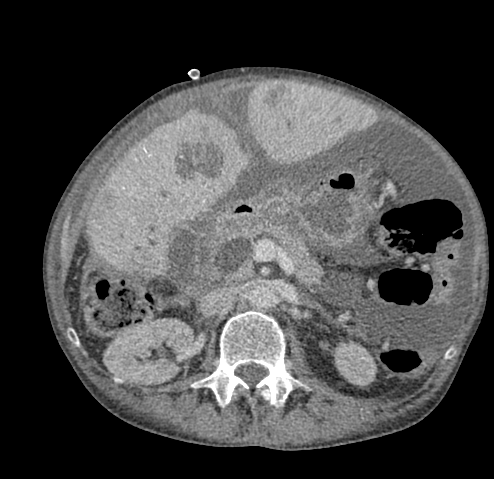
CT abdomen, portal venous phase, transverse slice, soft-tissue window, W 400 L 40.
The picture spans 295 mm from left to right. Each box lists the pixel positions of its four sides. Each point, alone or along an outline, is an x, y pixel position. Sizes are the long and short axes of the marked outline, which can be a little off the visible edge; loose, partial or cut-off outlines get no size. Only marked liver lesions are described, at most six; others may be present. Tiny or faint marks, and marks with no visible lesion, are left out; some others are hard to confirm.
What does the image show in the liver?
This slice shows four marked liver lesions. (1) Hypoattenuating mass lesion, mainly in the left lobe, at (200, 156). It is larger on the slices above. (2) Hypoattenuating lesion in the right lobe, at (142, 265). (3) Hypoattenuating focal lesion, in the left lobe, at (277, 100). (4) Hypoattenuating lesion, in the right liver lobe, at (108, 198). It is larger on the slices above.
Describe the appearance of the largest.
Lesion 1 is hypoattenuating to the liver parenchyma by about 55 HU (50 versus 105 HU). It enhances only in part, measuring from about 25 to 90 HU. It is well defined.